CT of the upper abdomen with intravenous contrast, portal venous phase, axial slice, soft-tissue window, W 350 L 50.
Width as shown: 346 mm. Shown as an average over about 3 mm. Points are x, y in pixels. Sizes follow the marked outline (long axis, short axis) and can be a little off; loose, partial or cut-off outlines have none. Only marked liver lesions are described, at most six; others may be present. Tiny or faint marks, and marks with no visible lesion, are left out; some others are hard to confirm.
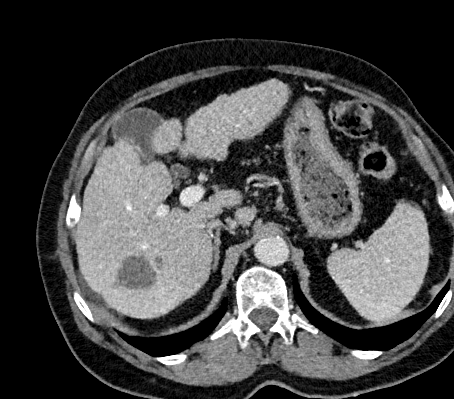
{"findings": "There is a hypoattenuating mass in the right liver lobe, posteriorly, measuring about 35 by 27 mm.", "appearance": "It is hypoattenuating to the liver parenchyma by about 80 HU (35 versus 115 HU). It is well defined.", "impression": "Hypoattenuating mass in the right liver lobe, 3.5 cm on this slice."}